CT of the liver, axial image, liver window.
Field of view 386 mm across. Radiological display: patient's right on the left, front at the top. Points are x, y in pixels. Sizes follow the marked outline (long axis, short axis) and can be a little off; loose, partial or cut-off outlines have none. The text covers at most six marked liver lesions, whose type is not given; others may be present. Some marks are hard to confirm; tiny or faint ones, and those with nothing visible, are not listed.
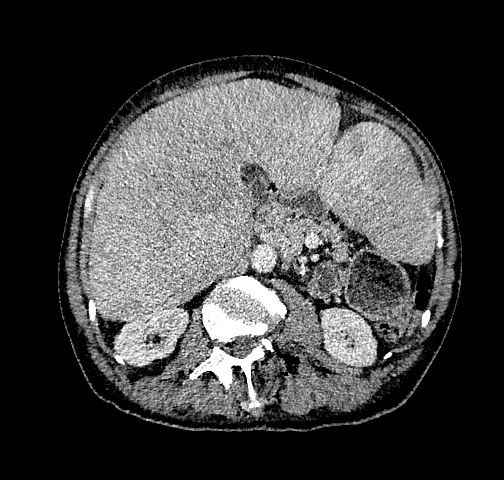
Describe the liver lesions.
This slice shows a slightly hypoattenuating lesion in the left lobe.
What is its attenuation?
It measures about 60 HU against about 75 HU in the liver around it.
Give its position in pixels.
Position: (357, 144).